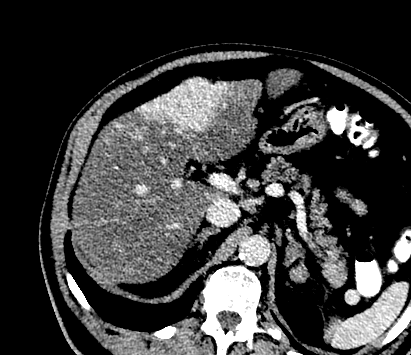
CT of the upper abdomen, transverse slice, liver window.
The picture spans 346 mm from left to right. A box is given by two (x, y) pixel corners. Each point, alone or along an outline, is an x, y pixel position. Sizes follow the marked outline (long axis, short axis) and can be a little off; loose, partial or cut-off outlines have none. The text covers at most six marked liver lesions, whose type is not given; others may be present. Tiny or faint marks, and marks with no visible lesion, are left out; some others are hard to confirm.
There is a lesion in the left liver lobe. Position: (193, 95).